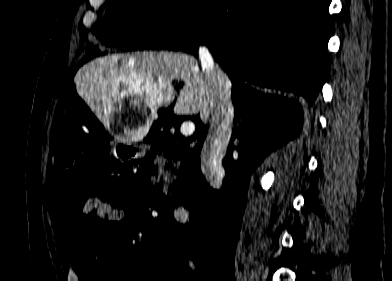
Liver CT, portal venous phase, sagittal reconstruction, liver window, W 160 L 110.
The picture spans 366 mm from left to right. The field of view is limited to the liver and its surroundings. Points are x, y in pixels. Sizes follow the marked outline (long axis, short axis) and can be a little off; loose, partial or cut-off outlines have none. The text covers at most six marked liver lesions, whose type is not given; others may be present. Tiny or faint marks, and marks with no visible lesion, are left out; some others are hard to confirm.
This plane shows at least two marked areas that join into one lesion outside it. (1a) 47 x 41 mm hypoattenuating part in the left lobe, at (129, 114). (1b) Hypoattenuating part, in the left lobe, at (122, 86). Part 1a's attenuation is about 60 HU; the adjacent liver is about 130 HU. It enhances only in part, measuring from about 35 to 105 HU.